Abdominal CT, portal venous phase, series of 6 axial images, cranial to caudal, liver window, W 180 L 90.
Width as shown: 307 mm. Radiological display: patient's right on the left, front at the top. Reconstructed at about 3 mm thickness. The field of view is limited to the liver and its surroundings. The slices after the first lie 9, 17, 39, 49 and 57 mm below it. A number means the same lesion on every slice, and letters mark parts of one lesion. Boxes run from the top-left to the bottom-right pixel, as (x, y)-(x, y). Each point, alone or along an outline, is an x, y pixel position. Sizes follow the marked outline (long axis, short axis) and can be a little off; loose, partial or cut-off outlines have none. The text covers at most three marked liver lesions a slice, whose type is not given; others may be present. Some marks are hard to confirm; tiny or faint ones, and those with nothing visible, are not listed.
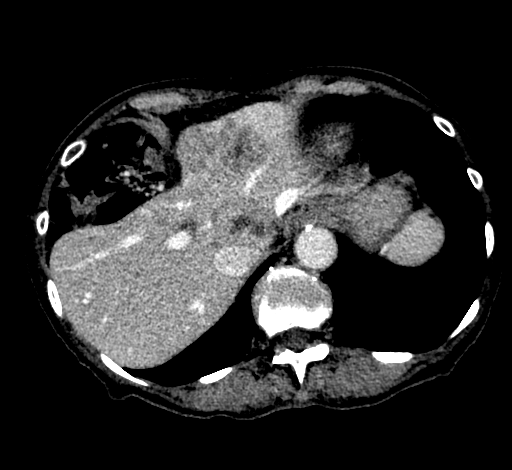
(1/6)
Two marked liver lesions are seen on this slice. (1) Ovoid hypoattenuating mass, 52 by 33 mm, in the liver, within (182, 119)-(268, 177). (2) Hypoattenuating lesion in the liver, at (250, 225). Lesion 1 is hypoattenuating to the liver parenchyma by about 20 HU (95 versus 115 HU).
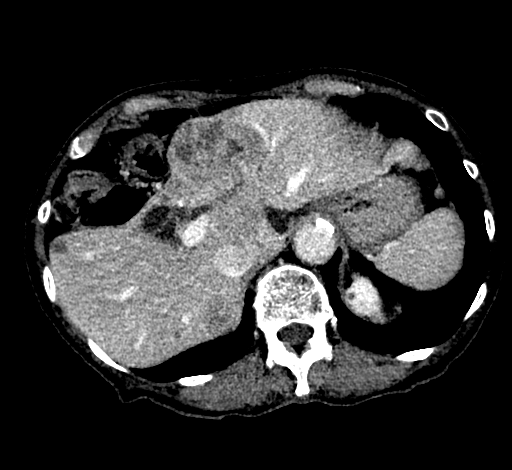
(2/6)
Four marked liver lesions are seen on this slice. (1) 56 by 43 mm ovoid mildly hypoattenuating lesion in the liver, within (173, 118)-(265, 188). (3) Hypoattenuating focal lesion, mostly in the right hepatic lobe, at (218, 314). This slice passes near its upper end. (4) Ovoid hypoattenuating focal lesion, 16 by 12 mm, in the liver, within (267, 209)-(288, 233). Lesion 1 measures about 90 HU against about 105 HU in the liver around it. It enhances unevenly, from about 55 to 110 HU.
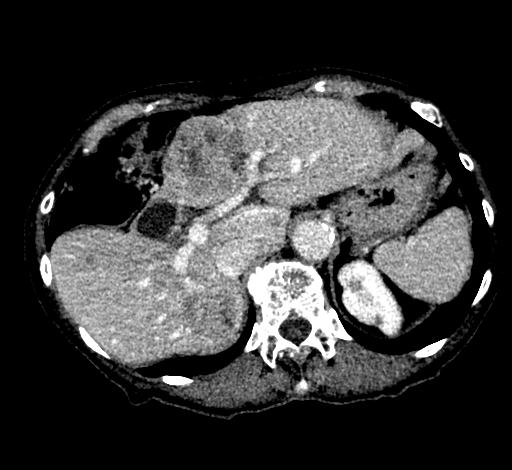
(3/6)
This slice shows three marked liver lesions. (1) 48 by 44 mm round hypoattenuating lesion in the liver, within (172, 118)-(247, 195). (3) Slightly hypoattenuating mass lesion, mostly in the right hepatic lobe, at (217, 316). (5) Hypoattenuating lesion, in the right lobe, at (90, 258). It is larger on the slices below. Lesion 1 is hypoattenuating to the liver parenchyma by about 25 HU (85 versus 110 HU).
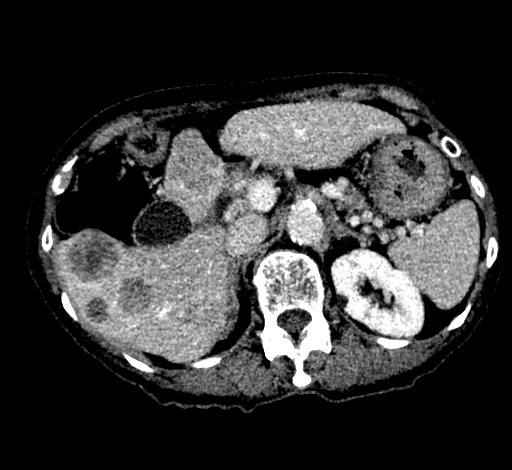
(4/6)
This slice shows at least three marked areas, which belong to at least two liver lesions. (5a) Round hypoattenuating part, 31 by 30 mm, in the right liver lobe, subcapsular, within (67, 232)-(118, 281). (5b) Rounded hypoattenuating part, 23 by 22 mm, in the right liver lobe, within (117, 279)-(152, 313). (6) Rounded hypoattenuating lesion, 15 by 14 mm, in the right hepatic lobe, within (86, 298)-(108, 321). Part 5a measures about 70 HU against about 115 HU in the liver around it.
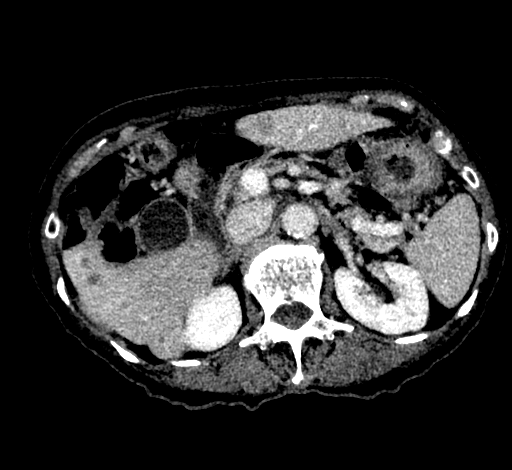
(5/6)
This slice shows two marked liver lesions. (7) Round hypoattenuating lesion, 10 by 8 mm, in the left liver lobe, within (258, 118)-(271, 133). (5) Hypoattenuating focal lesion in the right liver lobe, at (93, 278). This slice passes near its lower end. Lesion 7 measures about 95 HU against about 115 HU in the liver around it.
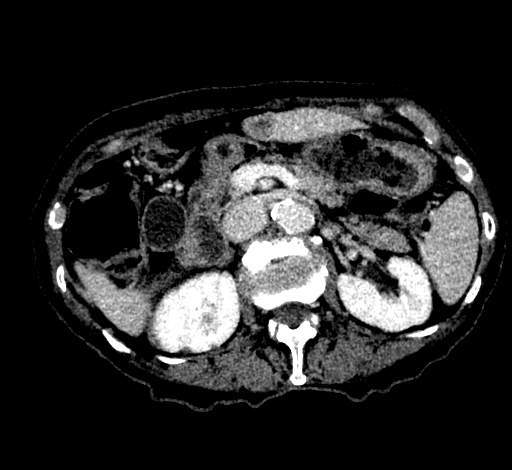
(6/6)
(7) Hypoattenuating lesion in the left liver lobe, about 14 by 12 mm. It measures about 70 HU against about 120 HU in the liver around it. Its bounding box is (251, 117)-(272, 136).
IMPRESSION: These slices show eight marked liver lesions in both lobes. The largest by volume spans 61 mm transverse, 50 mm anteroposterior and 57 mm craniocaudal, volume about 64 mL.